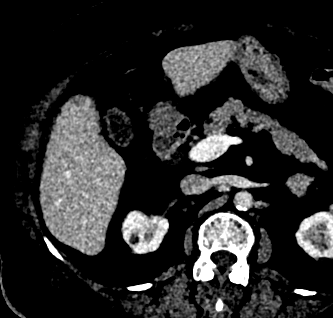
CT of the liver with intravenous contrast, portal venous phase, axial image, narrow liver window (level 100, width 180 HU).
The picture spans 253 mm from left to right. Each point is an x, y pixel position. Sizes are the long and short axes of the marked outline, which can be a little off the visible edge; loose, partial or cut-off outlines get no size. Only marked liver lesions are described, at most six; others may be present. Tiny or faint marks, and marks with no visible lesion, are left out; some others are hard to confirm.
{"findings": "This slice shows a hypoattenuating focal lesion in the right lobe, toward the front, subcapsular, about 0.7 cm.", "position": "(76, 100).", "impression": "Hypoattenuating focal lesion, 7 mm, in the right lobe."}